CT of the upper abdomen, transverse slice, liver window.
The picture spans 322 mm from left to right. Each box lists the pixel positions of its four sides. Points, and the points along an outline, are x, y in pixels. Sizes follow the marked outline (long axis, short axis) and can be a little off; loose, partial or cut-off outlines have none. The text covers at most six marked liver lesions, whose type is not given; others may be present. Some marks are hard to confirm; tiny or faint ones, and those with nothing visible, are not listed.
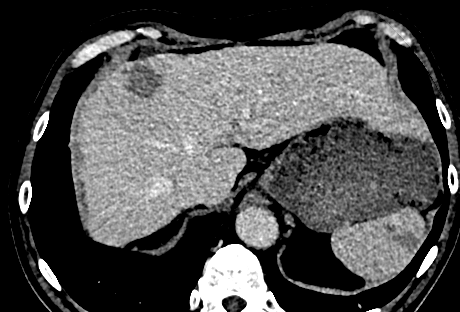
FINDINGS: Rounded hypoattenuating lesion in the liver, about 2.7 x 2.6 cm. It is hypoattenuating to the liver parenchyma by about 35 HU (65 versus 100 HU). Its edge follows (138, 63) (149, 65) (162, 78) (160, 88) (151, 97) (142, 98) (135, 96) (130, 93) (125, 86) (128, 70) (133, 65).
Conclusion: Rounded hypoattenuating lesion in the liver, up to 2.7 cm here.